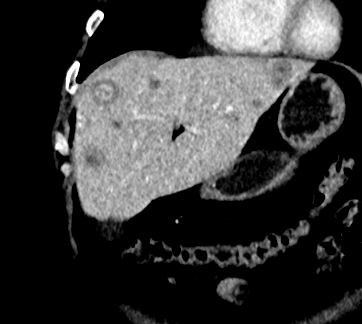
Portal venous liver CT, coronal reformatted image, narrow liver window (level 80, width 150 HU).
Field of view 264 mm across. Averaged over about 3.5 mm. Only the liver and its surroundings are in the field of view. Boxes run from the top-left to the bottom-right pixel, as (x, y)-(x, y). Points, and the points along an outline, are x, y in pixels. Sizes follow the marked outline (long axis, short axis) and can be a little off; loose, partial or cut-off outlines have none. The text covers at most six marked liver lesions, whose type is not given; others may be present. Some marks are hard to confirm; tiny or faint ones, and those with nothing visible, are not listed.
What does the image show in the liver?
This plane shows at least six marked liver lesions. (1) 2.4 x 2.1 cm round mildly hypoattenuating focal lesion mainly in the right lobe, within (89, 78)-(119, 107). (2) 2.2 x 1.6 cm ovoid hypoattenuating lesion in the left liver lobe, within (268, 59)-(290, 87). (3) Hypoattenuating lesion, 1.8 x 1.7 cm, in the right lobe, within (82, 146)-(104, 169). (4) Hypoattenuating focal lesion, 0.9 cm, in the liver, within (149, 79)-(160, 88). (5) 0.6 cm hypoattenuating focal lesion in the liver, within (113, 122)-(120, 128). (6) Hypoattenuating focal lesion, in the left liver lobe, at (257, 103). Only its margin lies in this plane. Lesions 4 and 5 are too small to characterize.
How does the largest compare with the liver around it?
Lesion 1's attenuation is about 90 HU; the adjacent liver is about 100 HU.